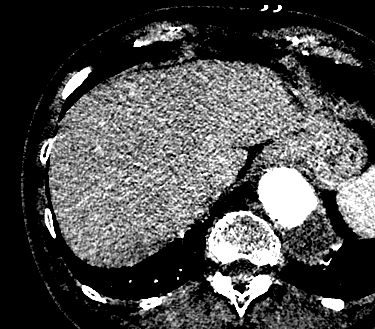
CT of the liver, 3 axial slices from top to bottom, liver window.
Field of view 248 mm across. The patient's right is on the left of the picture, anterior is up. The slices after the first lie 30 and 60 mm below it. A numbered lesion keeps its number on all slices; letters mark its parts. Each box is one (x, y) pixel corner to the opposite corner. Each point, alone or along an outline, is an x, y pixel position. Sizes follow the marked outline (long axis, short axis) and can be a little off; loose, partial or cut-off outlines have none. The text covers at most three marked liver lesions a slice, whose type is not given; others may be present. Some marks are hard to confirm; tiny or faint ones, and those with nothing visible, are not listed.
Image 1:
No marked lesion here.
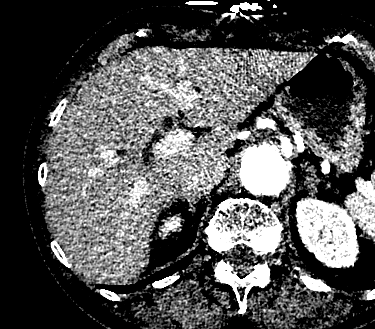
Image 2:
No focal liver lesion is marked on this slice.
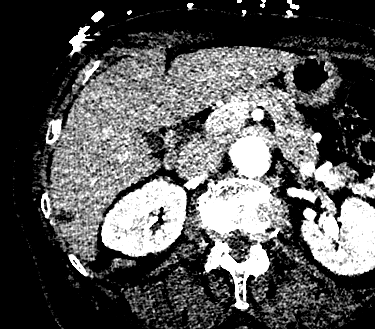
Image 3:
(1) Ovoid hypoattenuating lesion in the right lobe, about 12 by 8 mm. Its attenuation is about 25 HU; the adjacent liver is about 100 HU. It is well defined. Position: (55, 210) to (72, 221).
Conclusion: One liver lesion is marked in the scan in the right lobe. It spans 13 mm transverse, 8 mm anteroposterior and 8 mm craniocaudal, volume about 0.38 mL.